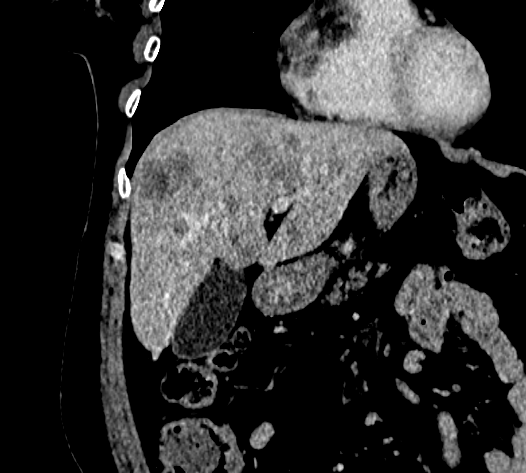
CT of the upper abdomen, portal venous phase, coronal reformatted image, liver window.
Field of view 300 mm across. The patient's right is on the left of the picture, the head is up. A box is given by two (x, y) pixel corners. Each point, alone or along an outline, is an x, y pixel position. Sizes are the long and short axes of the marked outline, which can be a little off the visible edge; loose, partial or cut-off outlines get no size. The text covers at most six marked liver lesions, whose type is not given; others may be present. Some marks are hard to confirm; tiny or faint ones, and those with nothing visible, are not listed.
Findings: This plane shows at least five marked liver lesions. (1) Lobulated mildly hypoattenuating lesion in the liver, at (278, 162). (2) Oval hypoattenuating mass lesion, 35 by 24 mm, in the right lobe, outline (181, 153) (187, 154) (192, 161) (193, 169) (189, 178) (180, 183) (172, 194) (164, 199) (148, 199) (145, 197) (139, 187) (140, 168) (143, 163) (152, 160) (167, 160). (3) Slightly hypoattenuating lesion in the left liver lobe, at (334, 165). This plane passes near its edge. (4) 10 by 8 mm ovoid hypoattenuating lesion in the liver, outline (290, 223) (295, 224) (301, 231) (301, 236) (298, 239) (292, 239) (287, 234) (286, 228). (5) Hypoattenuating lesion in the liver, at (247, 253). Lesion 1's attenuation is about 65 HU; the adjacent liver is about 80 HU. It could be a cluster of lesions or two adjacent lesions that have merged.
IMPRESSION: Multiple liver lesions in both lobes. All are hypoattenuating to the liver.